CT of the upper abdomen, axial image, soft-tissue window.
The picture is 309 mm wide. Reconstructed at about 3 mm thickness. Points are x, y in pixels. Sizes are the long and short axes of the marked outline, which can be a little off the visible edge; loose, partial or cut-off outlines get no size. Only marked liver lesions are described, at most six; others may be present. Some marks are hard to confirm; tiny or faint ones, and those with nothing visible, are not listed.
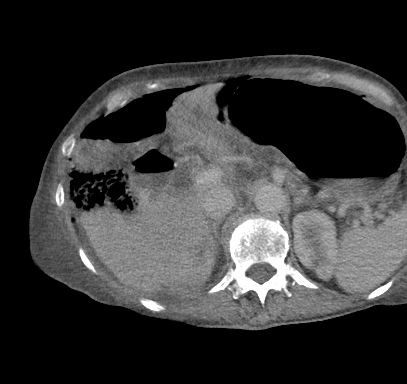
Description: A hypoattenuating focal lesion is seen in the right hepatic lobe. It is larger on the slices above. Its attenuation is about 50 HU; the adjacent liver is about 70 HU. Position: (200, 250).
Summary: Hypoattenuating focal lesion in the right hepatic lobe on this slice.